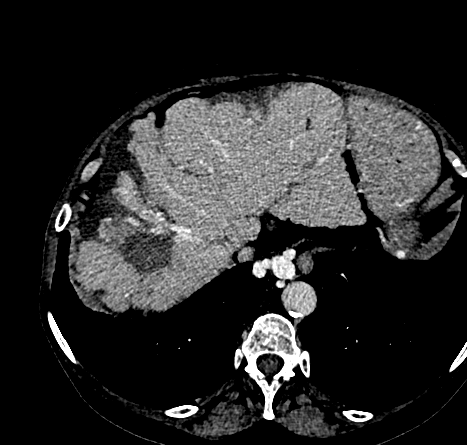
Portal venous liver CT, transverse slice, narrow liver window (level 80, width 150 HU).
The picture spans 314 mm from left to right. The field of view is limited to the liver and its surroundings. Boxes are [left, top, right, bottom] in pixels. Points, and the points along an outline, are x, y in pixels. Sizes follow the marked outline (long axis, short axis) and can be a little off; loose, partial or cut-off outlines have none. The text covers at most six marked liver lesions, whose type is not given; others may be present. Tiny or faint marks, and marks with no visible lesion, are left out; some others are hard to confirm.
A poorly enhancing, hypoattenuating lesion is seen in the right liver lobe. Its attenuation is about 45 HU; the adjacent liver is about 85 HU. Location on the image: (147, 252).